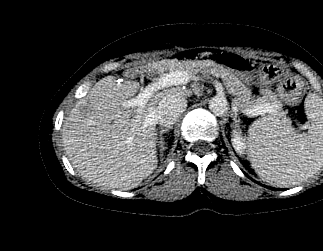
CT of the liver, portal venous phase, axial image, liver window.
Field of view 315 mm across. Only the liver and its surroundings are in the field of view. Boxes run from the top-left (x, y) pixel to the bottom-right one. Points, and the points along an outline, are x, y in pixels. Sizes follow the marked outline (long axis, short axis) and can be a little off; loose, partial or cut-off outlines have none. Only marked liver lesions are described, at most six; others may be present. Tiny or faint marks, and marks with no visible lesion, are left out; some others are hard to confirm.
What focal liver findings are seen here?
This slice shows a hypoattenuating lesion in the right hepatic lobe.
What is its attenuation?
Its attenuation is about 85 HU; the adjacent liver is about 105 HU.
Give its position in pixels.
Position: (86, 110).